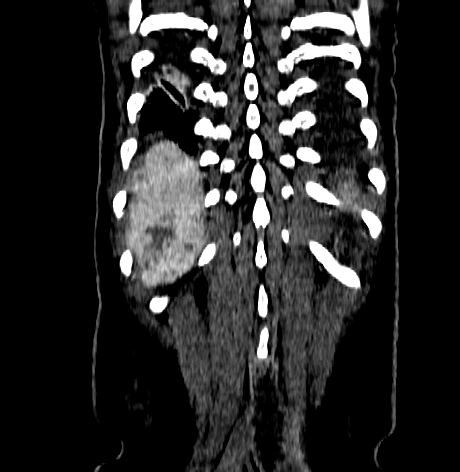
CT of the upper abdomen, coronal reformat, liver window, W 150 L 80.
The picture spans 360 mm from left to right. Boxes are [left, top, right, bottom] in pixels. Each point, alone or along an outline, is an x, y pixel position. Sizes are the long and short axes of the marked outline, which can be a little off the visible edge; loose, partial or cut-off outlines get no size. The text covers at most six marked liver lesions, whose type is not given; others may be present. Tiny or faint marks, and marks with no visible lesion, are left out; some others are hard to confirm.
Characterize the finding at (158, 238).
Hypoattenuating lesion in the right hepatic lobe. It measures about 55 HU against about 100 HU in the liver around it. It is heterogeneous, ranging from about 40 to 90 HU.
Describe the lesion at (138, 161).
Hypoattenuating focal lesion in the right lobe. Its attenuation is about 45 HU; the adjacent liver is about 90 HU.